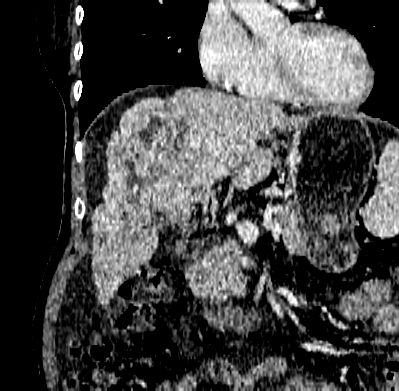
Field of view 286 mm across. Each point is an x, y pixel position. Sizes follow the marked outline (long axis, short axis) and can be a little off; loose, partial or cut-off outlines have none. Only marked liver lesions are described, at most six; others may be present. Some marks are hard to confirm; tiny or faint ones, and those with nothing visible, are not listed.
Portal venous CT of the liver, coronal reconstruction, narrow liver window (level 70, width 150 HU).
FINDINGS: There is a large lobulated slightly hypoattenuating mass lesion mostly in the right hepatic lobe. It measures about 75 HU against about 90 HU in the liver around it. It is partially enhancing, ranging from about 35 to 105 HU. It could be a cluster of lesions or two adjacent lesions that have merged. It lies at (161, 128).
Impression: Large lobulated slightly hypoattenuating mass lesion mostly in the right hepatic lobe on this plane.